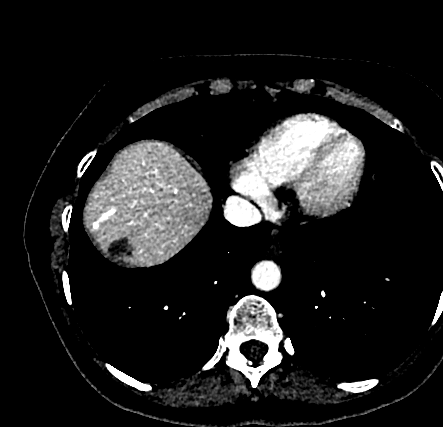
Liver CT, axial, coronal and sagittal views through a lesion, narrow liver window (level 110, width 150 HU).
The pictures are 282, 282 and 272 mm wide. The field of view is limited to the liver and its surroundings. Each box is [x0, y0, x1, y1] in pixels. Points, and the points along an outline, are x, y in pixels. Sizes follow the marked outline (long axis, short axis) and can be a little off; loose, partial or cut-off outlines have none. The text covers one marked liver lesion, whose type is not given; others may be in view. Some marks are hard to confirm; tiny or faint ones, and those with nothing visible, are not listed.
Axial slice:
This slice shows a rounded hypoattenuating lesion in the right lobe, about 1.6 x 1.3 cm. It is hypoattenuating to the liver parenchyma by about 75 HU (50 versus 125 HU). Its margin is well defined. Its edge follows 123,238 130,244 132,250 131,254 124,258 113,257 108,250 110,245 114,241.
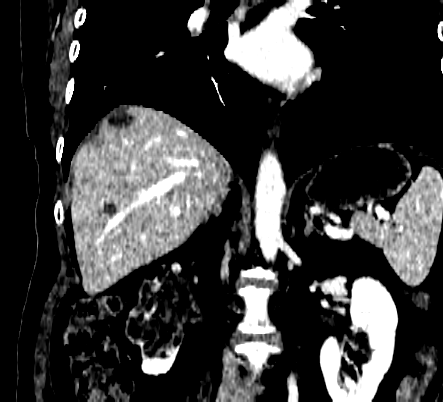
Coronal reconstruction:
1.6 x 1.2 cm. Its outline runs through 115,110 126,110 127,113 130,113 132,121 127,128 113,128 113,126 110,125 108,119 111,113 114,113.
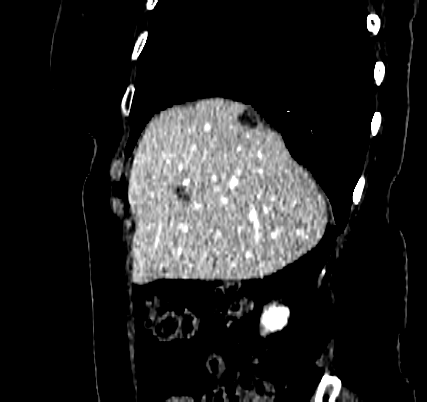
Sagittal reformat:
1.4 x 1.3 cm. Its edge follows 244,110 254,110 254,112 257,113 259,118 256,128 244,128 243,125 240,125 239,116 240,113 244,112.
Summary: The lesion is 1.6 x 1.4 x 1.2 cm in extent (transverse x anteroposterior x craniocaudal), about 1.3 mL.